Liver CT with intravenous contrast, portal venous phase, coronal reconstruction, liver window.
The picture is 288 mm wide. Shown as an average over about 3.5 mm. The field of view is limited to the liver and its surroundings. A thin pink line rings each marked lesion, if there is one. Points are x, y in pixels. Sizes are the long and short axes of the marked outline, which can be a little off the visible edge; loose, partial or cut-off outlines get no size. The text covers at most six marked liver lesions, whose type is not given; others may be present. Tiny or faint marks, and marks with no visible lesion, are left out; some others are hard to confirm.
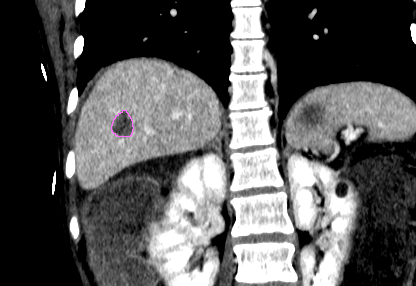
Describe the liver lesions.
A hypoattenuating, poorly enhancing lesion is seen in the right hepatic lobe; it measures about 18 by 14 mm on this plane.
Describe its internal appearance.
It measures about 55 HU against about 130 HU in the liver around it. It is well defined.